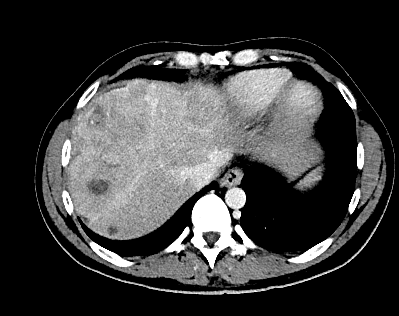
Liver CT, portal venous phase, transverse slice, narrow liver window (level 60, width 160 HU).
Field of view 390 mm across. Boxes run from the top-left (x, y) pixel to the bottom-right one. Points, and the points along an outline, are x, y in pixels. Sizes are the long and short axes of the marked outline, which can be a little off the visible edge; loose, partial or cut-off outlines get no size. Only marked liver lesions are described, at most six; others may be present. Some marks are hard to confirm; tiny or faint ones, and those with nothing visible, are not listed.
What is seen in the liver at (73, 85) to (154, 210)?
Oval almost isoattenuating mass lesion mainly in the right lobe, about 132 x 81 mm. Its attenuation is about 80 HU; the adjacent liver is about 85 HU.
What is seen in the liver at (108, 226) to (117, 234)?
Round hypoattenuating focal lesion in the right lobe, about 10 x 9 mm. Its attenuation is about 35 HU; the adjacent liver is about 75 HU.